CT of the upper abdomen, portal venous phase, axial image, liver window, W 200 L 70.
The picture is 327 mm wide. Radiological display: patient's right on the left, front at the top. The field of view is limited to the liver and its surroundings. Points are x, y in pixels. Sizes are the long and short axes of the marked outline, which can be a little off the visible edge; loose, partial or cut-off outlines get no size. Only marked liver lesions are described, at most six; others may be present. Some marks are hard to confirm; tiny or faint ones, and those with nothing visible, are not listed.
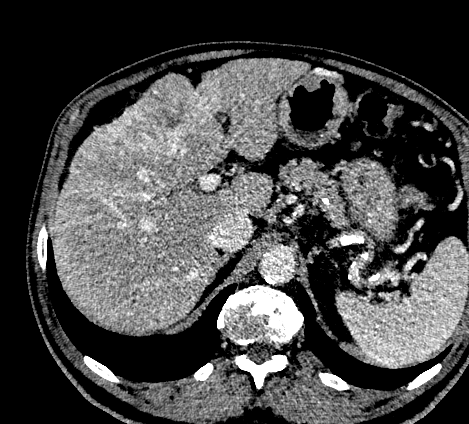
Description: Faintly hypoattenuating lesion in the liver, about 4.0 x 3.0 cm. It is hypoattenuating to the liver parenchyma by about 15 HU (85 versus 100 HU).
Impression: Faintly hypoattenuating lesion, 4.0 cm, in the liver.